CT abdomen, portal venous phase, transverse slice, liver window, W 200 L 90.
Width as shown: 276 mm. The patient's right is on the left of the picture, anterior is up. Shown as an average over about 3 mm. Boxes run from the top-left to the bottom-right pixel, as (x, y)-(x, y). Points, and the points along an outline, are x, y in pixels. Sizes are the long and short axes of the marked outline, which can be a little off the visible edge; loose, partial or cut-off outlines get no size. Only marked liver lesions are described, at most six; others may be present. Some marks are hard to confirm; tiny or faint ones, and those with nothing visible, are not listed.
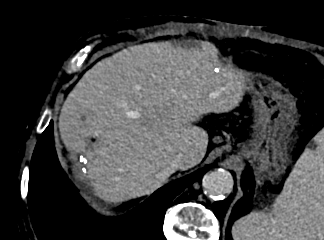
- Findings: Hypoattenuating lesion in the liver, about 0.5 cm. It is too small to characterize.
- Position: (90, 138)-(95, 142).
- Impression: Hypoattenuating lesion in the liver, 5 mm on this slice.